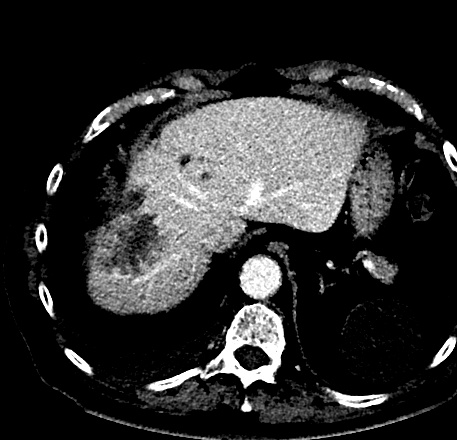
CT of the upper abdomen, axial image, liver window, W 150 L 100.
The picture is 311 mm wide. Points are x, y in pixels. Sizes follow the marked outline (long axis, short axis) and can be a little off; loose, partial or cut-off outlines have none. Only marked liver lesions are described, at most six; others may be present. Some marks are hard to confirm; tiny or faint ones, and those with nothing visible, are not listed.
This slice shows four marked areas, which belong to three liver lesions. (1a) Round hypoattenuating part, 4.9 x 4.3 cm, in the right liver lobe, at (131, 246). (2) 0.8 x 0.6 cm hypoattenuating lesion in the liver, at (185, 159). (1b) Hypoattenuating part in the right lobe, at (133, 202). (3) Hypoattenuating lesion, 0.6 cm, in the liver, at (204, 176). At this size, lesion 3 is too small to characterize. Part 1a is hypoattenuating to the liver parenchyma by about 50 HU (70 versus 120 HU). Its attenuation is heterogeneous, from about 40 to 110 HU.